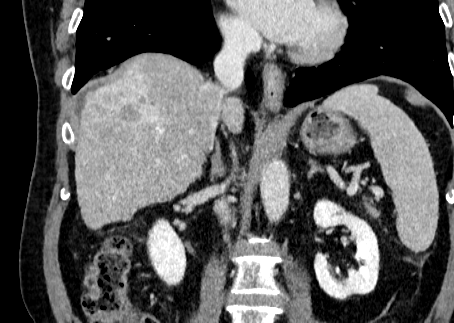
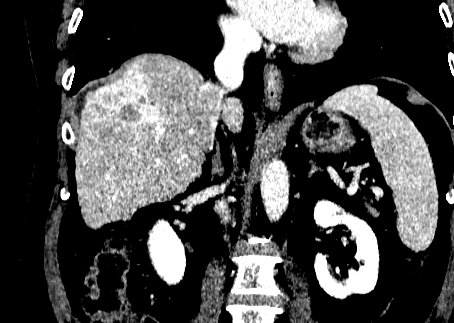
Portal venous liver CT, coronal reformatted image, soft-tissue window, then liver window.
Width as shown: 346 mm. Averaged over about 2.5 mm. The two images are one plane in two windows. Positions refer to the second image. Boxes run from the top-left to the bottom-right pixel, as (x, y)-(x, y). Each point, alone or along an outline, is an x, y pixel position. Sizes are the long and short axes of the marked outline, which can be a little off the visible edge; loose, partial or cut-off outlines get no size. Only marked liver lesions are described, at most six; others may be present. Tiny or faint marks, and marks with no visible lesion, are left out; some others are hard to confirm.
This plane shows a round hypoattenuating focal lesion in the right hepatic lobe, about 15 by 13 mm. It is hypoattenuating to the liver parenchyma by about 40 HU (85 versus 125 HU). Outline: (125, 105) (131, 105) (137, 110) (139, 113) (139, 117) (137, 120) (129, 121) (124, 120) (121, 117) (121, 109).